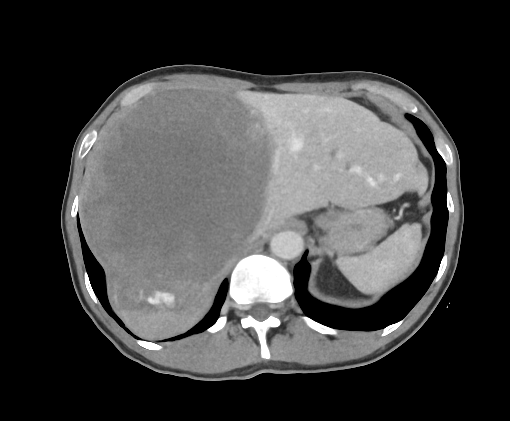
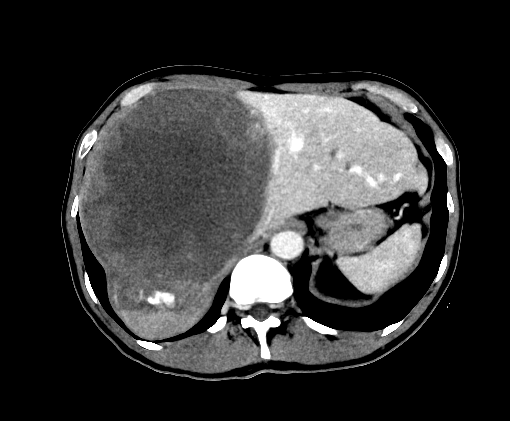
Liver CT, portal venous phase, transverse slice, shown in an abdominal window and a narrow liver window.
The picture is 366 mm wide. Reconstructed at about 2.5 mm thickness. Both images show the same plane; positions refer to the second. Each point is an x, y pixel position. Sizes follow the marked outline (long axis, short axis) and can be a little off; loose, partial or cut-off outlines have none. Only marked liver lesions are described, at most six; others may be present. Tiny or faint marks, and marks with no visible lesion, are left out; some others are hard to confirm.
On this image: Poorly enhancing, hypoattenuating mass lesion in the liver, about 169 x 126 mm. It is hypoattenuating to the liver parenchyma by about 50 HU (35 versus 85 HU).
Conclusion: Poorly enhancing, hypoattenuating mass lesion, 16.9 cm, in the liver.